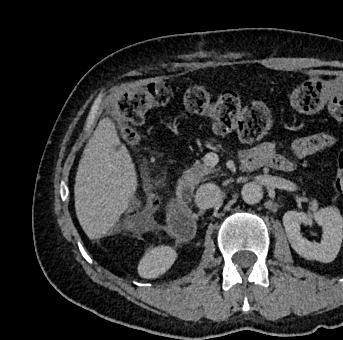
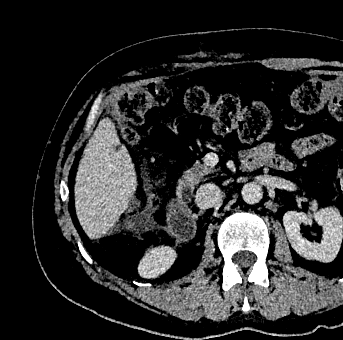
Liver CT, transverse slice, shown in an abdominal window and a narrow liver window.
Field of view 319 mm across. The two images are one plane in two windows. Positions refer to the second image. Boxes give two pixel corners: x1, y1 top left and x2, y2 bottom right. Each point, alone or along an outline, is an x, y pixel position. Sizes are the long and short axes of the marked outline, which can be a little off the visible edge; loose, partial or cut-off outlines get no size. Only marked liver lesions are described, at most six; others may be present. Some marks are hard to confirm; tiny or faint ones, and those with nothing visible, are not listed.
This slice shows a hypoattenuating focal lesion in the right liver lobe, about 6 mm. It is too small to characterize. Position: x1=115 y1=145 x2=120 y2=150.